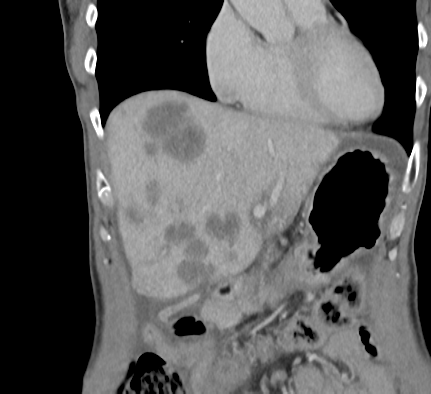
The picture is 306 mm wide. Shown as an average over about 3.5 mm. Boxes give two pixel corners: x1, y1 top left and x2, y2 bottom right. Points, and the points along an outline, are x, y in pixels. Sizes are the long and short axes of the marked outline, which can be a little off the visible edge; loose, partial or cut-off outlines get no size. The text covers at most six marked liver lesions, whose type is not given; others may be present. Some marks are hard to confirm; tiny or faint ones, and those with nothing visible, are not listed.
Portal venous CT of the liver, coronal reformat, soft-tissue window, W 350 L 50.
There are five marked areas on this plane; they are parts of two liver lesions. (1a) Hypoattenuating, poorly enhancing part, 62 x 46 mm overall, in the liver, outline 213,213 219,216 226,213 237,214 240,227 235,242 231,247 210,242 205,260 215,267 213,277 205,285 184,283 176,271 184,259 182,248 165,242 165,228 176,221 186,221 195,227 198,236 206,238 205,221. (2) 49 x 46 mm hypoattenuating, poorly enhancing mass lesion in the liver, outline 165,100 177,100 178,102 186,103 194,119 204,131 204,150 195,160 191,161 190,163 180,163 179,161 174,160 164,153 157,153 154,156 148,156 144,149 147,137 143,129 143,121 147,111 155,104 164,102. (1b) 16 x 13 mm poorly enhancing, hypoattenuating part in the right hepatic lobe, outline 134,205 141,206 146,210 147,216 143,222 133,223 126,218 126,210 128,207. (1c) 18 x 10 mm ovoid hypoattenuating part in the right hepatic lobe, outline 151,181 157,182 159,189 157,201 153,205 148,204 146,201 146,186 147,183. (1d) Hypoattenuating part, 7 mm, in the liver, within x1=227 y1=251 x2=235 y2=259. Part 1a is hypoattenuating to the liver parenchyma by about 40 HU (50 versus 90 HU). It could be a cluster of lesions or two adjacent lesions that have merged.